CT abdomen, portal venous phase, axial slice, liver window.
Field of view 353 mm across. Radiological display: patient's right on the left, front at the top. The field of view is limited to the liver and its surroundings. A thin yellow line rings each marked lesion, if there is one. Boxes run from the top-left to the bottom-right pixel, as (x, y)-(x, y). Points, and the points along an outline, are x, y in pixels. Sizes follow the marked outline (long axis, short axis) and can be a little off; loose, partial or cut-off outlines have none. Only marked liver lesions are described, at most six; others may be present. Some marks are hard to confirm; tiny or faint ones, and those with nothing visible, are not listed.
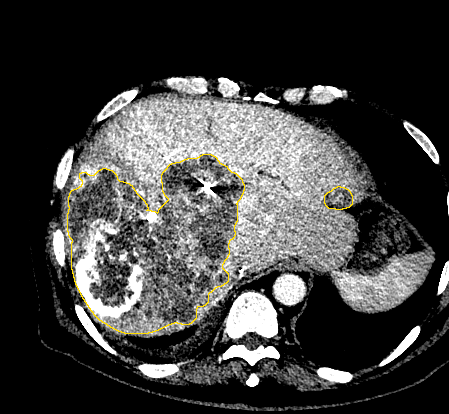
Two marked liver lesions are seen on this slice. (1) Heterogeneous lesion, 15.6 x 14.1 cm, in the liver, at (138, 271). (2) 2.2 x 1.7 cm hypoattenuating focal lesion in the left lobe, at (339, 198). Lesion 1 contains markedly hyperattenuating material (over 500 HU) at (83, 282).